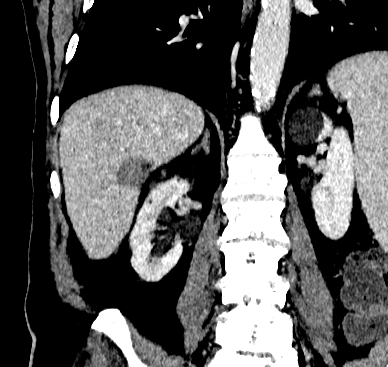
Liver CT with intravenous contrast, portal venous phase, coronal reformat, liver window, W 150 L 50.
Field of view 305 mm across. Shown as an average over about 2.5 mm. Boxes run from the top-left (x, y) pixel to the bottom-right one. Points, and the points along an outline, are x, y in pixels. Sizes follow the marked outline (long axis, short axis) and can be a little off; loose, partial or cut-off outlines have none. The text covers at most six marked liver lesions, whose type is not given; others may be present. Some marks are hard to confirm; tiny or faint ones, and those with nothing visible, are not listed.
- Findings: Oval poorly enhancing, hypoattenuating lesion in the right liver lobe, subcapsular, about 32 x 24 mm.
- Appearance: Its attenuation is about 40 HU; the adjacent liver is about 75 HU.
- Position: Its bounding box is (116, 156) to (152, 187).
- Impression: Oval poorly enhancing, hypoattenuating lesion, 3.2 cm, in the right liver lobe.